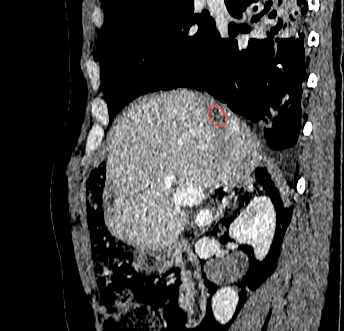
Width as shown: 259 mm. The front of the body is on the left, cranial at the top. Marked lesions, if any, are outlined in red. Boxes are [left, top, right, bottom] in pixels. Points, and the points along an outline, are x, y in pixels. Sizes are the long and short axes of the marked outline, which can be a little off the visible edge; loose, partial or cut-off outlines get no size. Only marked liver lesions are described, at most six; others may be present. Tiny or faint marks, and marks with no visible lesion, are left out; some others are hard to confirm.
CT of the upper abdomen with intravenous contrast, portal venous phase, sagittal reformatted image, liver window.
- Findings: There is an ovoid poorly enhancing, hypoattenuating lesion in the right lobe, toward the back, measuring about 16 x 11 mm.
- Appearance: It measures about 45 HU against about 85 HU in the liver around it.
- Impression: Ovoid poorly enhancing, hypoattenuating lesion in the right lobe, up to 1.6 cm here.